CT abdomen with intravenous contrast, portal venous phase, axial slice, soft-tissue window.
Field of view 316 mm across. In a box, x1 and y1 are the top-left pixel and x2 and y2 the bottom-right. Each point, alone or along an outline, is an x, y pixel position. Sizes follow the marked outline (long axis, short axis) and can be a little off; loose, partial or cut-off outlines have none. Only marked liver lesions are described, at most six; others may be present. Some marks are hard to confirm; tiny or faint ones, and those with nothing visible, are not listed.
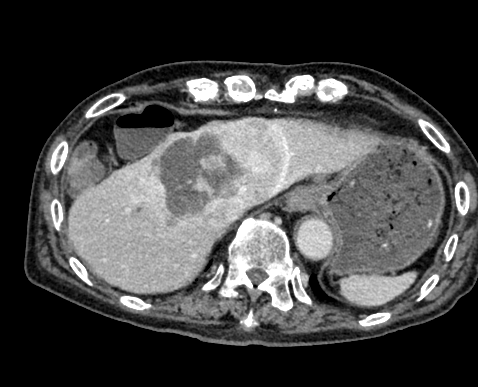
- Findings: There is a mass lesion with heterogeneous contrast enhancement in the liver, measuring about 88 by 57 mm.
- Appearance: It is partially enhancing, ranging from about 30 to 175 HU.
- Position: Its edge follows 241,120 253,120 266,125 281,143 282,165 273,185 262,197 250,202 234,201 217,190 199,211 172,216 166,205 166,190 154,162 180,137 195,137 205,132 215,136 217,140 229,125.
- Impression: Mass lesion with heterogeneous contrast enhancement, 8.8 cm, in the liver.